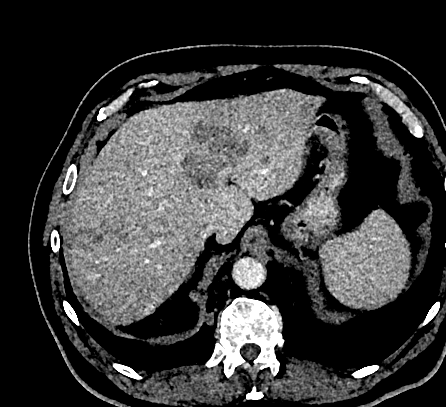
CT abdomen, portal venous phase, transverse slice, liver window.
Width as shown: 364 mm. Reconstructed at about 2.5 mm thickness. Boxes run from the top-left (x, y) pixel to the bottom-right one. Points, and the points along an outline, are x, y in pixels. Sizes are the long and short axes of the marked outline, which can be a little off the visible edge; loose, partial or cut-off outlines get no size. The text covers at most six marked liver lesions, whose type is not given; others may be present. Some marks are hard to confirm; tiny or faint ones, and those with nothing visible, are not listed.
This slice shows at least three marked liver lesions. (1) 65 by 50 mm hypoattenuating mass mainly in the left lobe, outline 215,113 222,113 229,119 233,130 248,142 249,148 247,153 240,157 234,165 228,165 219,172 215,187 198,188 192,185 187,178 181,165 181,161 185,155 194,148 190,136 192,128 199,121 205,121. (2) 6 mm hypoattenuating focal lesion in the right lobe, within (95, 235) to (102, 241). (3) 4 mm hypoattenuating lesion in the left hepatic lobe, outline 265,158 267,158 267,161 264,160. At this size, lesions 2 and 3 are too small to characterize. Lesion 1's attenuation is about 65 HU; the adjacent liver is about 85 HU.